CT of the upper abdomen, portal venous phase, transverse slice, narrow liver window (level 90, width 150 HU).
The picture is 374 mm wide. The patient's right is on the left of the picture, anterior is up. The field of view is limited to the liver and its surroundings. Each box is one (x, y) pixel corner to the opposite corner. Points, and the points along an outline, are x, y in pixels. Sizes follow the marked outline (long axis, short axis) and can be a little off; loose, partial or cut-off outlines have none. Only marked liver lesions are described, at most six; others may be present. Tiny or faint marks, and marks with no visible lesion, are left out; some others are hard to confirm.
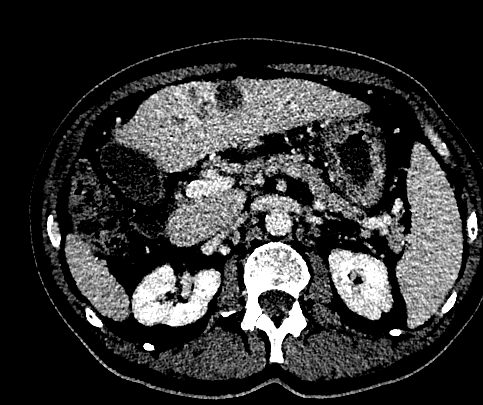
- Findings: This slice shows two marked areas that join into one lesion outside it. (1a) Rounded hypoattenuating part, in the left lobe, at (229, 97). It is larger on the slices above. (1b) Hypoattenuating part, in the liver, at (193, 94). This slice passes near its lower end.
- Appearance: Part 1a is hypoattenuating to the liver parenchyma by about 70 HU (35 versus 105 HU). It is well circumscribed.